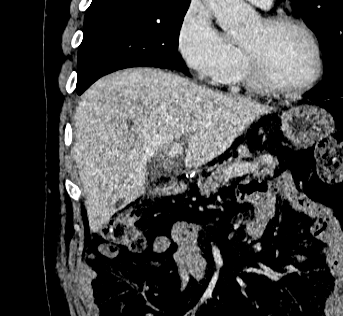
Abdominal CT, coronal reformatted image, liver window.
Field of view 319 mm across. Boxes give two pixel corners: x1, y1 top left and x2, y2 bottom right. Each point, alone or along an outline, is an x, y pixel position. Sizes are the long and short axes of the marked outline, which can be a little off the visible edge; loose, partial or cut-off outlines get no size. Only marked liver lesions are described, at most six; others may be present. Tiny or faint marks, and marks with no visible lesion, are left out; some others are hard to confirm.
There is an oval hypoattenuating focal lesion in the right hepatic lobe, measuring about 10 x 7 mm. It is hypoattenuating to the liver parenchyma by about 55 HU (20 versus 75 HU). It is well defined. Its outline runs through 118,199 123,199 123,202 119,207 116,207 115,204.